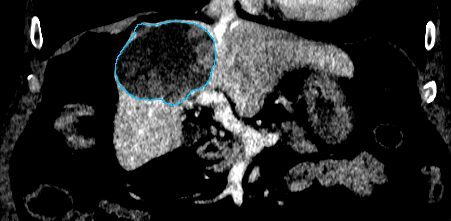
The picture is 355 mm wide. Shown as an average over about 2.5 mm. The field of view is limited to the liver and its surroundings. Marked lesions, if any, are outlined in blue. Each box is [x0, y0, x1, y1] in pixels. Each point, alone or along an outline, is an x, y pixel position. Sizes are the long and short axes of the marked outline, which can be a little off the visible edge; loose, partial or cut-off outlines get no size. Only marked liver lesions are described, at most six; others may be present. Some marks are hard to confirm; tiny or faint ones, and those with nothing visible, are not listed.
Portal venous abdominal CT, coronal reformatted image, liver window, W 160 L 110.
This plane shows a rounded hypoattenuating mass in the liver, abutting the liver capsule, about 81 by 68 mm. It is hypoattenuating to the liver parenchyma by about 85 HU (50 versus 135 HU). It is partially enhancing.